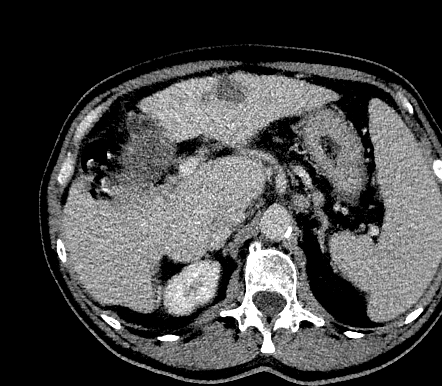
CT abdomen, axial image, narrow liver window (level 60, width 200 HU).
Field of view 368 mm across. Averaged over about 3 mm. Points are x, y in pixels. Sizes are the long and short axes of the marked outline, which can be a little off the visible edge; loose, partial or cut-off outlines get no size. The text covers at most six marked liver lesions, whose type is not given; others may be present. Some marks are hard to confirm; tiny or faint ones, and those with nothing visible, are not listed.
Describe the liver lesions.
This slice shows two marked areas that join into one lesion outside it. (1a) Hypoattenuating part, in the right hepatic lobe, at (148, 154). It is larger on the slices above. (1b) Hypoattenuating part mostly in the left hepatic lobe, at (228, 88). It is larger on the slices above.
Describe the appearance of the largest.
Part 1a is hypoattenuating to the liver parenchyma by about 35 HU (35 versus 70 HU).